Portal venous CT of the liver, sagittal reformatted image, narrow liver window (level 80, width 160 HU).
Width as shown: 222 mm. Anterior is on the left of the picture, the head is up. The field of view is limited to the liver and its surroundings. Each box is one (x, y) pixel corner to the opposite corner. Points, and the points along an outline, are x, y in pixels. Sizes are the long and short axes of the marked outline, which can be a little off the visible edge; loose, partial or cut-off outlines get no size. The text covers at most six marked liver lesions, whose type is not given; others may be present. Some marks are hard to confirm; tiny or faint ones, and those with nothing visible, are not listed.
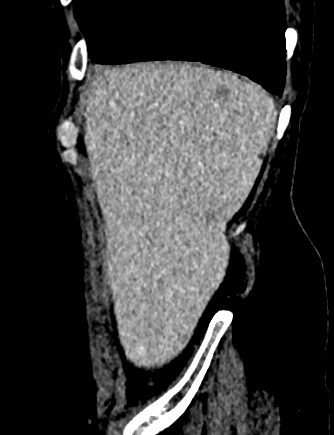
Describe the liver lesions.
Hypoattenuating lesion in the right lobe, posteriorly, about 10 by 8 mm.
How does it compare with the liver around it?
It measures about 65 HU against about 95 HU in the liver around it.
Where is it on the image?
It lies within (215, 86) to (229, 97).